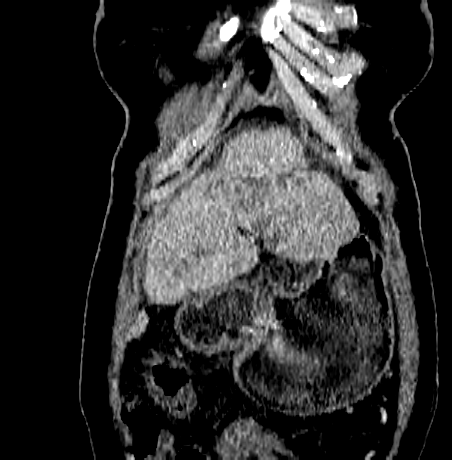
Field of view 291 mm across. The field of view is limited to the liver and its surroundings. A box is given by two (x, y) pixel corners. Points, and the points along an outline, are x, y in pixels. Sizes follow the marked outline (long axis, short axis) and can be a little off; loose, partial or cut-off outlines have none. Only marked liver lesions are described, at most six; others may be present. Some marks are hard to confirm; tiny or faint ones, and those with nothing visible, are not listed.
Liver CT, portal venous phase, coronal reconstruction, liver window, W 200 L 70.
This plane shows a mildly hypoattenuating lesion in the left hepatic lobe. Its attenuation is about 75 HU; the adjacent liver is about 90 HU. It shows heterogeneous contrast enhancement, from about 40 to 105 HU. It may consist of adjoining lesions. Location on the image: (255, 192).